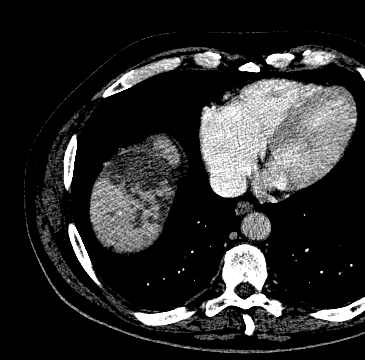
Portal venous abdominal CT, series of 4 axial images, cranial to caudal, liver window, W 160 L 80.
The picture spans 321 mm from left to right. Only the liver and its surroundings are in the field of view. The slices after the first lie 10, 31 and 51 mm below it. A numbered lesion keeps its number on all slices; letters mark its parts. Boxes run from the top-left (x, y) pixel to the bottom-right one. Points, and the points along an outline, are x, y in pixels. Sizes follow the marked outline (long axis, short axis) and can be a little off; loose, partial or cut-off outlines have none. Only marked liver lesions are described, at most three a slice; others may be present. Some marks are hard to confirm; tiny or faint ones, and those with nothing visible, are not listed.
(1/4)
This slice shows at least two marked liver lesions. (1) Large hypoattenuating, poorly enhancing mass lesion mostly in the right hepatic lobe, at (143, 173). (2) Oval hypoattenuating, poorly enhancing focal lesion, 1.7 x 1.3 cm, in the right lobe, within (130, 210) to (145, 228). Lesion 1's attenuation is about 40 HU; the adjacent liver is about 85 HU.
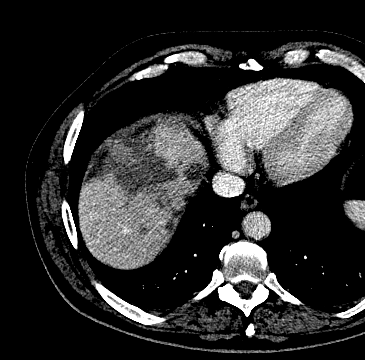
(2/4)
This slice shows at least four marked liver lesions. (1) Large hypoattenuating, poorly enhancing mass, mainly in the right lobe, at (134, 165). (3) 1.9 x 1.6 cm hypoattenuating lesion in the liver, within (183, 163) to (203, 180). (2) Hypoattenuating lesion, in the right liver lobe, posteriorly, at (142, 229). This slice passes near its lower end. Lesion 1 measures about 45 HU against about 90 HU in the liver around it. Its outline is notched, as when neighboring lesions touch.
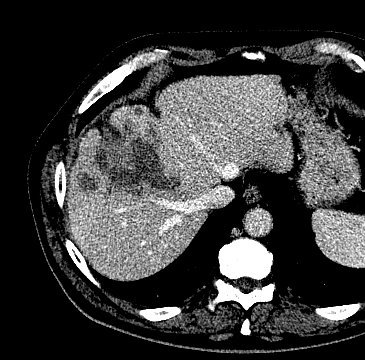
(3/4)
This slice shows two marked areas that join into one lesion outside it. (1a) Large lobulated hypoattenuating, poorly enhancing part mainly in the right lobe, at (132, 164). (1b) Round poorly enhancing, hypoattenuating part, 1.0 x 0.9 cm, in the right lobe, anteriorly, within (134, 107) to (143, 117). Part 1a's attenuation is about 55 HU; the adjacent liver is about 90 HU. It could be a cluster of lesions or two adjacent lesions that have merged.
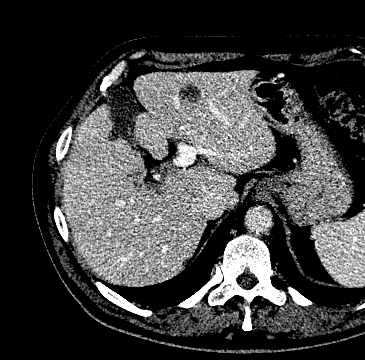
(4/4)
(4) Rounded poorly enhancing, hypoattenuating lesion in the left liver lobe, about 1.9 x 1.7 cm. It measures about 35 HU against about 100 HU in the liver around it. It lies within (179, 84) to (200, 102).
IMPRESSION: These slices show five marked liver lesions in both lobes.